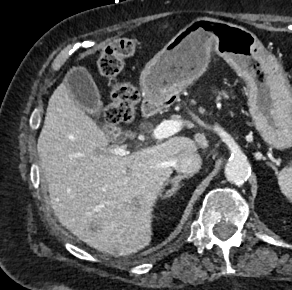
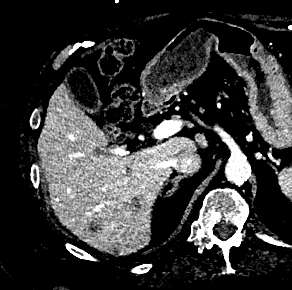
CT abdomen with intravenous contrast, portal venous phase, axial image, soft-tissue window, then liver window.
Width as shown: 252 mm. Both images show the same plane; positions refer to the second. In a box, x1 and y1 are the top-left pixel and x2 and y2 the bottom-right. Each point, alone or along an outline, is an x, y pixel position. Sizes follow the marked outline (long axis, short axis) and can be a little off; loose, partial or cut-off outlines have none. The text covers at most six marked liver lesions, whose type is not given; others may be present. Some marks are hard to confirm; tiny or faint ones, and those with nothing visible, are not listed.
- Findings: This slice shows three marked liver lesions. (1) 12 by 11 mm hypoattenuating focal lesion in the right liver lobe, toward the back, within x1=88 y1=221 x2=100 y2=233. (2) Hypoattenuating focal lesion, 12 by 11 mm, in the right hepatic lobe, posteriorly, within x1=129 y1=197 x2=141 y2=210. (3) Hypoattenuating lesion, 6 mm, in the right liver lobe, posteriorly, within x1=112 y1=248 x2=118 y2=253. Lesion 3 is too small to characterize.
- Appearance: Lesion 1 measures about 60 HU against about 110 HU in the liver around it.
- Impression: Multiple liver lesions in the right lobe, up to 1.2 cm here. All are hypoattenuating to the liver.